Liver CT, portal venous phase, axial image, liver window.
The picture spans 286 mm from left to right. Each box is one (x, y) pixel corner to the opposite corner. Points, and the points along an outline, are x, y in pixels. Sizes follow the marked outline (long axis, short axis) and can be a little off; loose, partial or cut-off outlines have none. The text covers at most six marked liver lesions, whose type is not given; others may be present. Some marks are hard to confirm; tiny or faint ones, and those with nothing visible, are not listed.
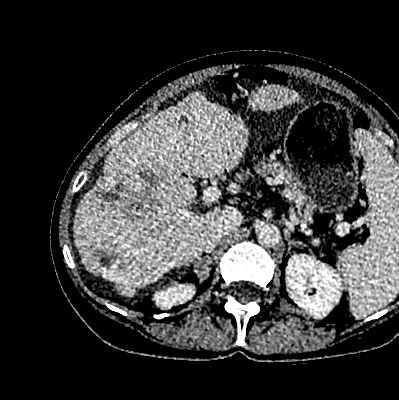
On this image: This slice shows two marked liver lesions. (1) Faintly hypoattenuating mass in the right liver lobe, at (137, 204). (2) 16 x 10 mm oval hypoattenuating, poorly enhancing lesion in the right lobe, within (96, 250) to (114, 267). Lesion 1 is hypoattenuating to the liver parenchyma by about 15 HU (75 versus 90 HU).
Impression: Multiple liver lesions in the right lobe.